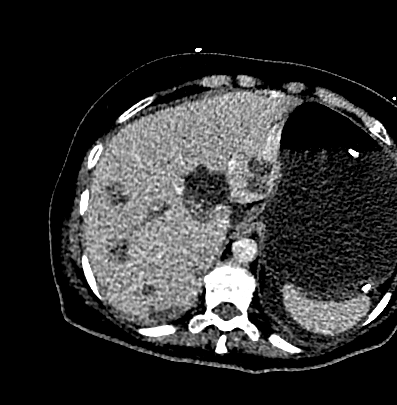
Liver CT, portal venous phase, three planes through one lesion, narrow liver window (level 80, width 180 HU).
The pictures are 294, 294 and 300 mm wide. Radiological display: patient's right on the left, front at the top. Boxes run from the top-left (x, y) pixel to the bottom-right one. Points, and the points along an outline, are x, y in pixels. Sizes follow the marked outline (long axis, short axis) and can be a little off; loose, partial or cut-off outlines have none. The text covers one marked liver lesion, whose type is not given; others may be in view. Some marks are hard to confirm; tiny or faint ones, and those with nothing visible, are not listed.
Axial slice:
Hypoattenuating mass lesion in the liver, about 42 by 34 mm. Its attenuation is about 25 HU; the adjacent liver is about 95 HU. It is partially enhancing, ranging from about 0 to 75 HU. It is well defined. Its outline runs through 198,166 203,166 211,172 218,172 223,174 228,184 227,198 221,203 217,204 210,211 210,219 206,222 200,222 194,219 183,204 185,177 194,171.
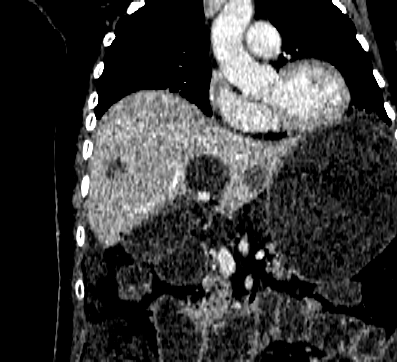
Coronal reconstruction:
34 by 29 mm. Outline: 195,157 216,157 217,159 219,159 220,162 222,162 223,165 225,165 228,170 228,183 223,191 220,192 220,194 209,194 208,191 191,191 190,188 187,188 184,183 185,170 191,159 194,159.
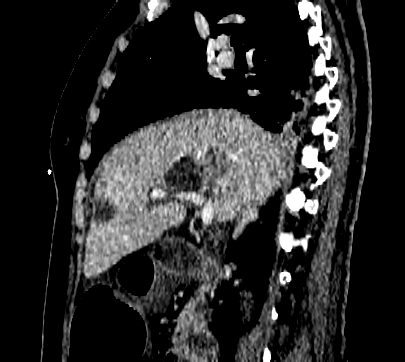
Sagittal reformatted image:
49 by 28 mm. Its outline runs through 208,149 224,151 228,162 225,172 223,172 220,177 217,177 214,183 204,185 200,191 177,191 176,188 172,188 171,185 166,183 166,173 173,167 175,162 178,162 182,157 195,157 198,159 199,157 203,157.
Conclusion: The lesion has a longest axial diameter of 43 mm over all slices, spans 34 mm from top to bottom and holds about 21 mL.